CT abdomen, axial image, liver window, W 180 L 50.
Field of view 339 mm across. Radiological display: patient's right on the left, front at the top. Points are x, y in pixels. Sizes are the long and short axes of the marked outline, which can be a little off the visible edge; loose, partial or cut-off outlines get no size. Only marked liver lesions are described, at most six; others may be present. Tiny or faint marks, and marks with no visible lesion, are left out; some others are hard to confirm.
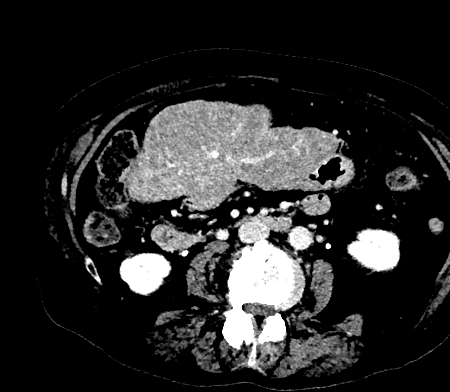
This slice shows a faintly hypoattenuating focal lesion in the left hepatic lobe. Its attenuation is about 65 HU; the adjacent liver is about 75 HU. Location on the image: (252, 129).